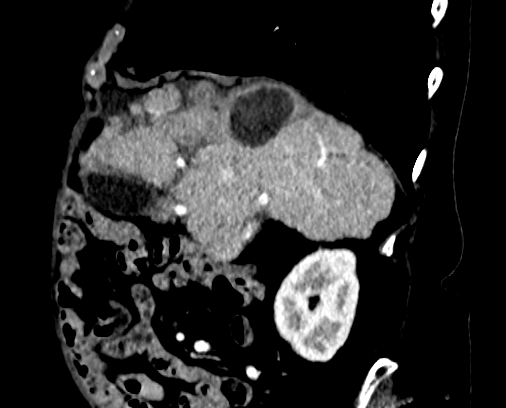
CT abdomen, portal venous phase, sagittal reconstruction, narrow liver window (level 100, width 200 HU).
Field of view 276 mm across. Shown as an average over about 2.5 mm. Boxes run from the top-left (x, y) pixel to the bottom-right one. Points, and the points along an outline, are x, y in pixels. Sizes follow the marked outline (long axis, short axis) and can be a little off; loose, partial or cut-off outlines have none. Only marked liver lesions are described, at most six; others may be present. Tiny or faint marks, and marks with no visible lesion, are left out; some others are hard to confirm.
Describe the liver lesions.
Hypoattenuating, poorly enhancing lesion in the right liver lobe, about 39 by 31 mm.
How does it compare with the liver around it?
It measures about 35 HU against about 120 HU in the liver around it.
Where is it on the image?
Its bounding box is (229, 84) to (292, 147).